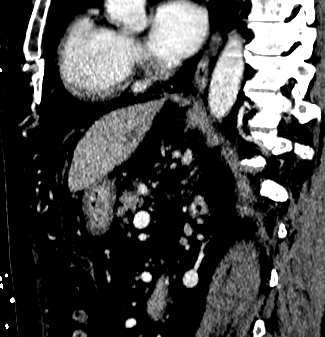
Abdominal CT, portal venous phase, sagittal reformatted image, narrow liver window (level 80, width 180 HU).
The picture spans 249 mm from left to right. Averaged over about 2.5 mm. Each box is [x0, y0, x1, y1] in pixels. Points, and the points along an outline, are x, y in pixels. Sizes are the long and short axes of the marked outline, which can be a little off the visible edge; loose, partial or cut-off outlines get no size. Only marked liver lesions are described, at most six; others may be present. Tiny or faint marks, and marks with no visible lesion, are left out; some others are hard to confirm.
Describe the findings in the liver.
A hypoattenuating focal lesion is seen in the left liver lobe.
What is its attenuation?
Its attenuation is about 65 HU; the adjacent liver is about 90 HU.
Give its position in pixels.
Position: (130, 134).